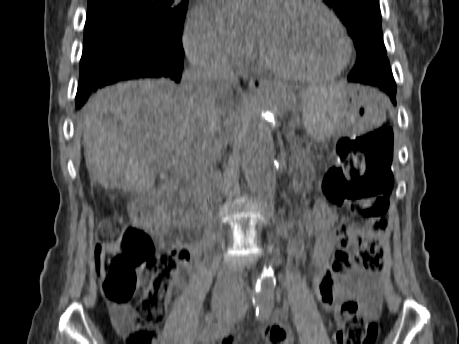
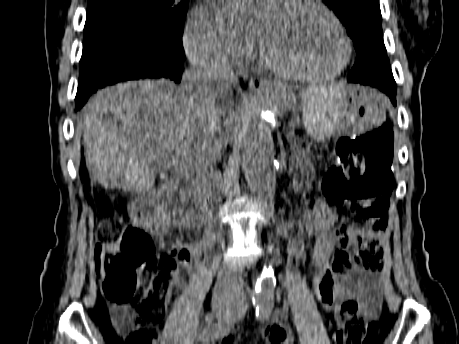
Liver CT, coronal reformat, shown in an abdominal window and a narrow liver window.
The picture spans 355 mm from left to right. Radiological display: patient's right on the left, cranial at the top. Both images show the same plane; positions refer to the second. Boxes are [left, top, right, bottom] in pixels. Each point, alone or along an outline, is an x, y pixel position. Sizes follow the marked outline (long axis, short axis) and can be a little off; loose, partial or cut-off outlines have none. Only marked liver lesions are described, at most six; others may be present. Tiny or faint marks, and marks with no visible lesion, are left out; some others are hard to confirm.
{"findings": "Large mass lesion in the right hepatic lobe.", "position": "(151, 127).", "impression": "Large mass lesion in the right hepatic lobe on this plane."}